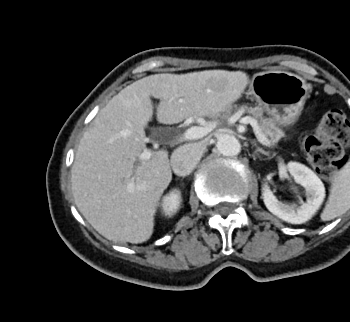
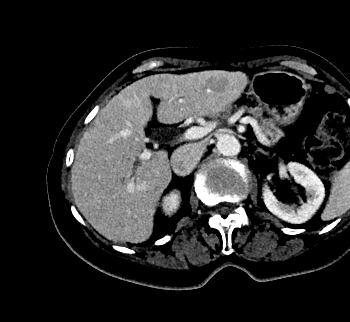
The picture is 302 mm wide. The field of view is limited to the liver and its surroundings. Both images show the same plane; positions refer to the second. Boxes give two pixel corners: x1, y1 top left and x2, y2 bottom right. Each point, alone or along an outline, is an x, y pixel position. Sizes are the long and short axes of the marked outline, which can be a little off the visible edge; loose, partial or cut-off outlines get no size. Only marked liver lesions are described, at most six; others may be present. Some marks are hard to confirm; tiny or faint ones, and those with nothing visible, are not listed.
Portal venous abdominal CT, axial slice, shown in an abdominal window and a narrow liver window.
FINDINGS: There is a rounded hypoattenuating lesion in the left liver lobe, measuring about 1.8 x 1.6 cm. It is hypoattenuating to the liver parenchyma by about 20 HU (105 versus 125 HU). Its edge follows 216,74 222,75 227,80 226,88 220,92 211,90 207,85 208,79 211,76.
Impression: Rounded hypoattenuating lesion, 1.8 cm, in the left liver lobe.